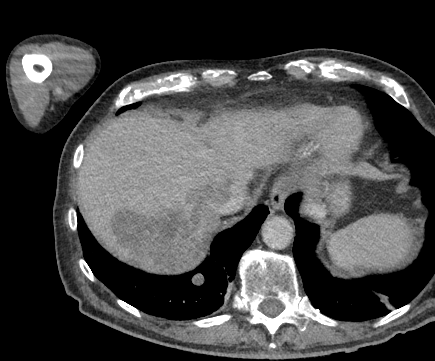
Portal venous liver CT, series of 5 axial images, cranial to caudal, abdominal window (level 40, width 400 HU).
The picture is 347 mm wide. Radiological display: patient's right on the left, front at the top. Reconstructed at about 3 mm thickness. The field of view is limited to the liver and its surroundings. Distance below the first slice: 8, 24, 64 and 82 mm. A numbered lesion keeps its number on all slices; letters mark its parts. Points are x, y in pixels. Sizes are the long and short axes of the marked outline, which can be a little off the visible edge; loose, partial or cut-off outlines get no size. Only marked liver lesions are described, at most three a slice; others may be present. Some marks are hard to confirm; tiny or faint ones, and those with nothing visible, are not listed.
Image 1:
(1) A large hypoattenuating, poorly enhancing mass lesion is seen mainly in the right lobe. It is hypoattenuating to the liver parenchyma by about 40 HU (40 versus 80 HU). It may consist of adjoining lesions. Location on the image: (170, 236).
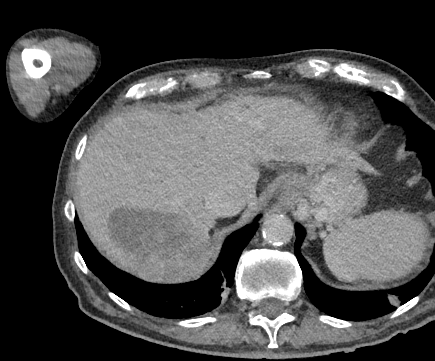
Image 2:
(1) There is a large poorly enhancing, hypoattenuating mass in the right liver lobe. Its attenuation is about 40 HU; the adjacent liver is about 75 HU. Position: (148, 238).
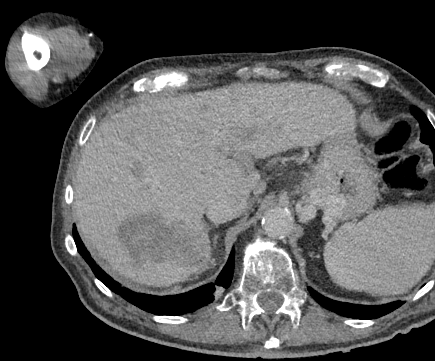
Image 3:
(1) Poorly enhancing, hypoattenuating mass in the right liver lobe, about 74 by 45 mm. It measures about 45 HU against about 85 HU in the liver around it.
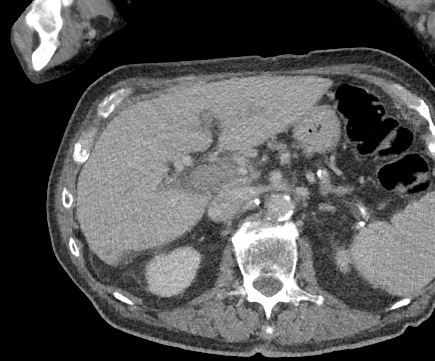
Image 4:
(2) This slice shows a hypoattenuating lesion in the liver. It measures about 50 HU against about 75 HU in the liver around it. It may consist of adjoining lesions. It lies at (210, 175).
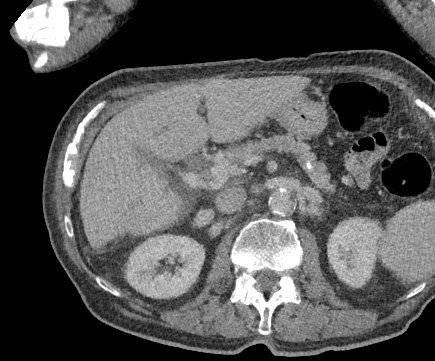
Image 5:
No focal liver lesion is marked on this slice.
IMPRESSION: Two marked liver lesions are seen on these slices.